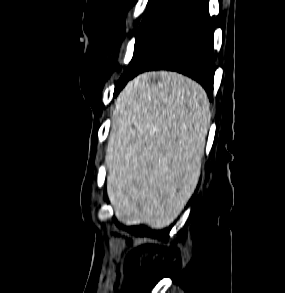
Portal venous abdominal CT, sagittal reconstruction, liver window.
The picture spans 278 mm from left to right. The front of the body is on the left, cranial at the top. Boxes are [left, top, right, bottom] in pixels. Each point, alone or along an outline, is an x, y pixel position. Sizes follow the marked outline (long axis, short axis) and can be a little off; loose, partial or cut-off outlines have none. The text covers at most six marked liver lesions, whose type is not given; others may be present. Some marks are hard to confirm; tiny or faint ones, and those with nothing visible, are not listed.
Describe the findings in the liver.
Two focal liver lesions are marked on this plane. (1) 13 by 10 mm oval hypoattenuating focal lesion in the right liver lobe, within [148, 76, 160, 85]. (2) Hypoattenuating focal lesion, 5 mm, in the right hepatic lobe, within [131, 125, 134, 128]. Lesion 2 is too small to characterize.
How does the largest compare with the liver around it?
Lesion 1 is hypoattenuating to the liver parenchyma by about 30 HU (80 versus 110 HU).